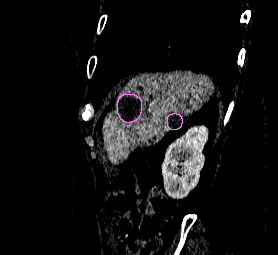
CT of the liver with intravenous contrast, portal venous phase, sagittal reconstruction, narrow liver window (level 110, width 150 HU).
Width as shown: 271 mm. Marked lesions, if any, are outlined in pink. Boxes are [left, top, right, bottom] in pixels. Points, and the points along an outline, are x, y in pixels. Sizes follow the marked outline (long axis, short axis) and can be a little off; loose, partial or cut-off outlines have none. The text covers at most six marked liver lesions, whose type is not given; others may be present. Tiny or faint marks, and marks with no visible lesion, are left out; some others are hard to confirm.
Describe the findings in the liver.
Two focal liver lesions are marked on this plane. (1) 27 x 23 mm rounded hypoattenuating, poorly enhancing focal lesion in the right hepatic lobe, at (129, 106). (2) Rounded poorly enhancing, hypoattenuating focal lesion, 15 x 14 mm, in the right hepatic lobe, abutting the liver capsule, at (174, 121).
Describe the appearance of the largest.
Lesion 1 measures about 35 HU against about 95 HU in the liver around it.